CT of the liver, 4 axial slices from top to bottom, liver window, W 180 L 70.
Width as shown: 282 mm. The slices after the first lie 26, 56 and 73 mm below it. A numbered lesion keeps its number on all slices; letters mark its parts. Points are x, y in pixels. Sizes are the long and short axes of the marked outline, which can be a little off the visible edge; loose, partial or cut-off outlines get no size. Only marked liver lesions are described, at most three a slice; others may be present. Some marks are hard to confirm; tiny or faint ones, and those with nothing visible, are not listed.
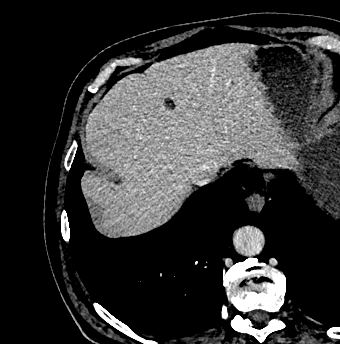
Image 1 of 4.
(1) Hypoattenuating lesion in the liver, about 1.0 x 0.8 cm. It is hypoattenuating to the liver parenchyma by about 80 HU (10 versus 90 HU). It is well circumscribed. Position: (168, 103).
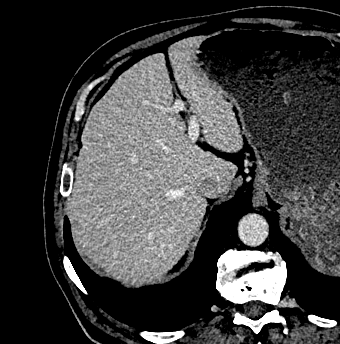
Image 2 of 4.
No marked lesion here.
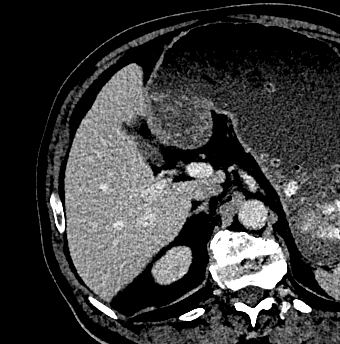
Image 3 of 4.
No marked lesion here.
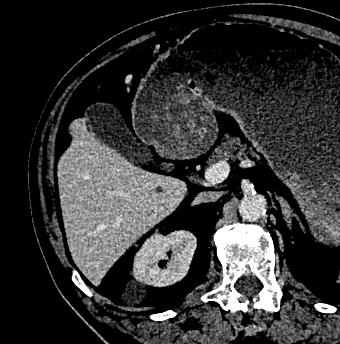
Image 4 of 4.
(2) Hypoattenuating focal lesion in the right hepatic lobe, about 0.6 cm. At this size it is too small to characterize. Position: (159, 189).
IMPRESSION: Two liver lesions are marked in the scan. The largest has a longest axial diameter of 11 mm over all slices, spans 9 mm from top to bottom and holds about 0.42 mL.